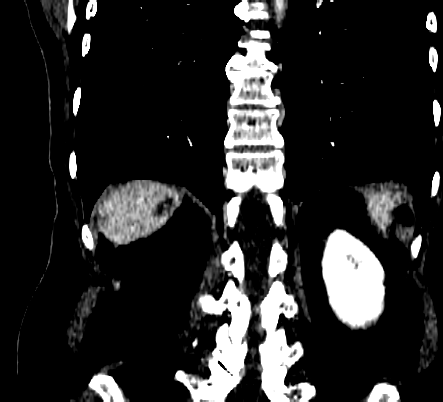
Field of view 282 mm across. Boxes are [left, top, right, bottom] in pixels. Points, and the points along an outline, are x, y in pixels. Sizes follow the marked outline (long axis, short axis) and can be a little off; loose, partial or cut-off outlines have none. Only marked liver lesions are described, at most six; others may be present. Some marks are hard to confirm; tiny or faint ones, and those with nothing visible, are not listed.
Abdominal CT, coronal reformatted image, liver window.
On this image: This plane shows an ovoid hypoattenuating focal lesion in the right hepatic lobe, about 16 x 10 mm. It is hypoattenuating to the liver parenchyma by about 65 HU (60 versus 125 HU). It is well defined. It lies within [154, 198, 174, 216].
Impression: Ovoid hypoattenuating focal lesion in the right hepatic lobe, up to 1.6 cm here.